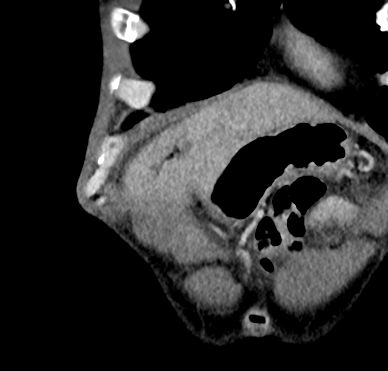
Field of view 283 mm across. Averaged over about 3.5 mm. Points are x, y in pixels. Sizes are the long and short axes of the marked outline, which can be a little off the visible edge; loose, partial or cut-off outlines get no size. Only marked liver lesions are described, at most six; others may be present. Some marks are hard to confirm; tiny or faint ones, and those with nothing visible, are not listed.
CT of the liver, coronal reformatted image, narrow liver window (level 70, width 200 HU).
Findings: There is a hypoattenuating lesion in the liver, measuring about 8 mm. At this size it is too small to characterize. Location on the image: (186, 145).
IMPRESSION: Hypoattenuating lesion in the liver, 8 mm on this plane.